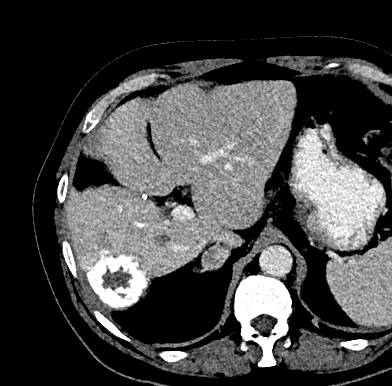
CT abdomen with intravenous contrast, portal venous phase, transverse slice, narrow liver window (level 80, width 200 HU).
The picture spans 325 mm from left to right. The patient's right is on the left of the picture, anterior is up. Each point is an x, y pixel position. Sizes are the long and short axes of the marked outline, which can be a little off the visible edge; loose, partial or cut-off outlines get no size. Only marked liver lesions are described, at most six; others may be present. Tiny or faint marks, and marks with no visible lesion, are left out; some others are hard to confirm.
This slice shows at least three marked areas, which belong to at least two liver lesions. (1a) Round heterogeneous part, in the right lobe, posteriorly, subcapsular, at (118, 279). It is larger on the slices above. (2) Oval hypoattenuating lesion, in the left hepatic lobe, at (207, 88). It is larger on the slices below. (1b) Hypoattenuating part in the right hepatic lobe, at (162, 239). This slice passes near its lower end. Part 1a contains markedly hyperattenuating material (over 300 HU).